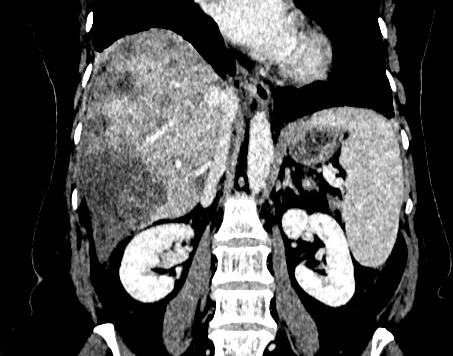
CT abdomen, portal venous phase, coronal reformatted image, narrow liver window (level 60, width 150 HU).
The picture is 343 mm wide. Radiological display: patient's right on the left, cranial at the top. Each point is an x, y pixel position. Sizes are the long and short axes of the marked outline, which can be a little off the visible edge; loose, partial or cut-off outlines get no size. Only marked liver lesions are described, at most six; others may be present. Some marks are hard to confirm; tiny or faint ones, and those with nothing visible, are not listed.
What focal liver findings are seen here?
One marked liver lesion appears as four separate parts on this plane. (1a) Large lobulated poorly enhancing, hypoattenuating part in the right liver lobe, at (122, 193). (1b) Large hypoattenuating part, in the right liver lobe, at (113, 81). (1c) Faintly hypoattenuating part, 15 x 12 mm, in the right lobe, at (171, 46). (1d) 9 x 7 mm hypoattenuating part in the right hepatic lobe, at (172, 63).
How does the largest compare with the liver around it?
Part 1a measures about 35 HU against about 80 HU in the liver around it. It could be a cluster of lesions or two adjacent lesions that have merged.